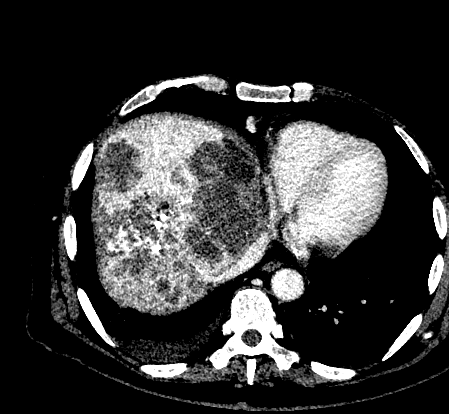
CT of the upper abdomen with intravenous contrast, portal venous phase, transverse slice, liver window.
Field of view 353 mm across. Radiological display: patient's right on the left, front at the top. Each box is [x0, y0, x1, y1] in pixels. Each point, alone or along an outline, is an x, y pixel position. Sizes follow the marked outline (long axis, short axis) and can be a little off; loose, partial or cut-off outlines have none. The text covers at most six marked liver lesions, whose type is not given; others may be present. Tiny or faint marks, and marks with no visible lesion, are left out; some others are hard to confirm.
- Findings: This slice shows two marked areas that join into one lesion outside it. (1a) Hypoattenuating part, 155 x 126 mm overall, in the liver, subcapsular, within [90, 139, 263, 313]. (1b) Hypoattenuating part in the liver, at (178, 179).
- Appearance: Part 1a measures about 70 HU against about 115 HU in the liver around it. It is heterogeneous, ranging from about 30 to 130 HU. It may consist of adjoining lesions. It contains markedly hyperattenuating material (over 1000 HU) at (155, 248).